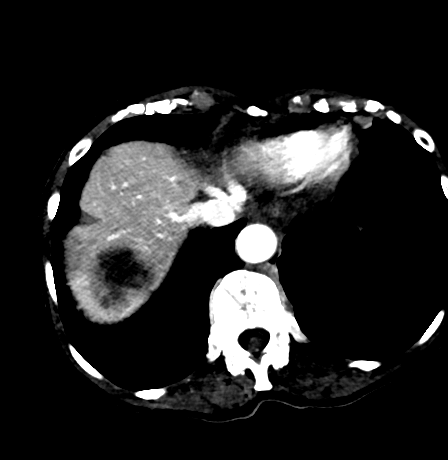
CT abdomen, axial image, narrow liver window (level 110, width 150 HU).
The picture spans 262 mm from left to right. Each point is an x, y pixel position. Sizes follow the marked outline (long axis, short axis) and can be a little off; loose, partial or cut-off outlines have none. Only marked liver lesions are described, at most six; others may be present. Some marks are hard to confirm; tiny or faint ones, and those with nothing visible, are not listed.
There is a round hypoattenuating lesion in the right liver lobe, measuring about 38 by 36 mm. Its attenuation is about 55 HU; the adjacent liver is about 125 HU. It is heterogeneous, ranging from about 30 to 100 HU.